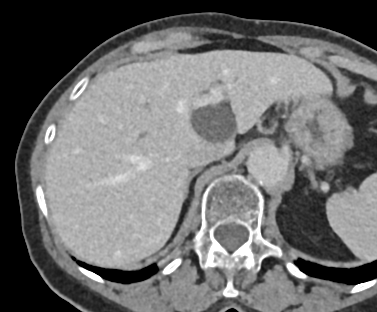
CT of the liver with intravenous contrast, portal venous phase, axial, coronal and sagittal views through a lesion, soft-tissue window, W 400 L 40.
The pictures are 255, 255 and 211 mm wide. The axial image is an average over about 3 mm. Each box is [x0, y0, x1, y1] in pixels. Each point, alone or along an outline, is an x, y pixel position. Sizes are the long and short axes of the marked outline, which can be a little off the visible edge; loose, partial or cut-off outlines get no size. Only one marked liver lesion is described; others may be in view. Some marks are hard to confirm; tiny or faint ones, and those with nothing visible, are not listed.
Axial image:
Hypoattenuating focal lesion in the liver, about 3.1 x 2.7 cm. It is hypoattenuating to the liver parenchyma by about 100 HU (15 versus 115 HU). It is well defined. It lies within [191, 104, 235, 142].
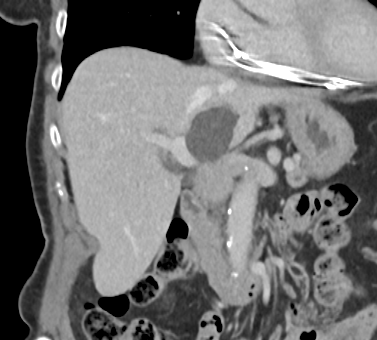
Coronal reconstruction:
4.0 x 3.0 cm. It lies within [187, 105, 236, 159].
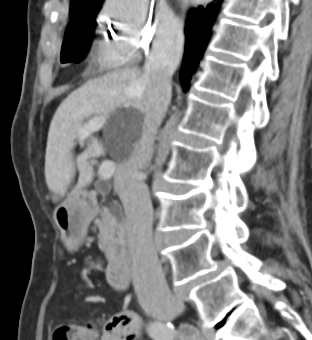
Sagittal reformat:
3.6 x 2.6 cm. Position: [104, 107, 143, 159].
Conclusion: The lesion spans 34 mm transverse, 27 mm anteroposterior and 37 mm craniocaudal, volume about 16 mL.